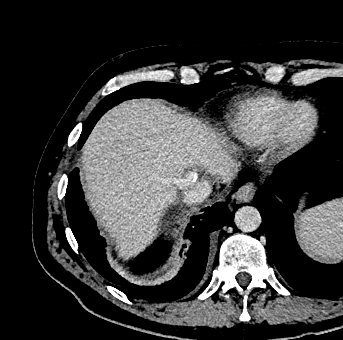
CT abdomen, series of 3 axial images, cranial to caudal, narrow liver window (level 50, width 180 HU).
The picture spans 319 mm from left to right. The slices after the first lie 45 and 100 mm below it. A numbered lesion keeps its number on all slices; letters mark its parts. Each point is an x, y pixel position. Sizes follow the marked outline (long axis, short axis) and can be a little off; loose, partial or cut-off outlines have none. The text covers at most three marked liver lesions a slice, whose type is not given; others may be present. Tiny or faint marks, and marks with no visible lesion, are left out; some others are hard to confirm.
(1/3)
No liver lesion is outlined on this slice.
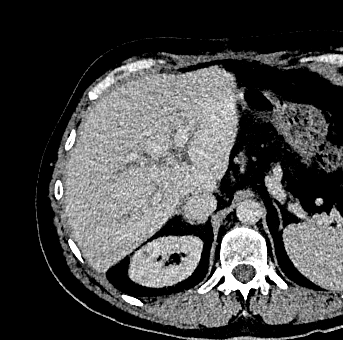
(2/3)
No focal liver lesion is marked on this slice.
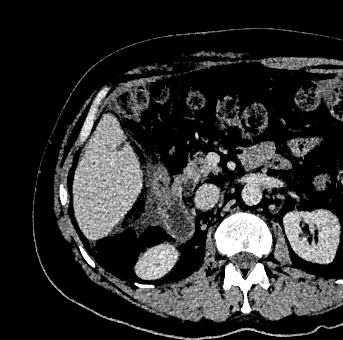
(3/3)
(1) A hypoattenuating focal lesion is seen in the right hepatic lobe; it measures about 9 x 6 mm on this slice. At this size it is too small to characterize. It lies at (122, 145).
Conclusion: One marked liver lesion is seen on these slices in the right lobe.